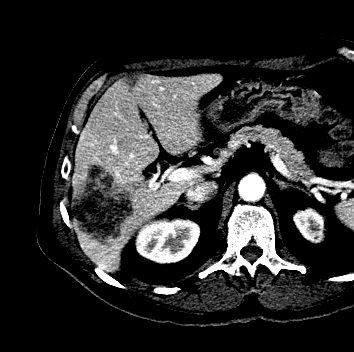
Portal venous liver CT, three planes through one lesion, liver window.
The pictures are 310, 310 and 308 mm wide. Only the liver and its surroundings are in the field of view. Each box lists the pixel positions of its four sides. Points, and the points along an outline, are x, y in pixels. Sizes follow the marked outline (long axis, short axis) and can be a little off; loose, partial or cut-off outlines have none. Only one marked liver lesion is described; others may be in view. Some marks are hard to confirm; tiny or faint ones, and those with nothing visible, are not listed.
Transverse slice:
This slice shows a hypoattenuating mass in the right hepatic lobe, about 68 x 54 mm. It is hypoattenuating to the liver parenchyma by about 75 HU (45 versus 120 HU). It enhances only in part, measuring from about 20 to 85 HU. It lies within left=71, top=165, right=132, bottom=241.
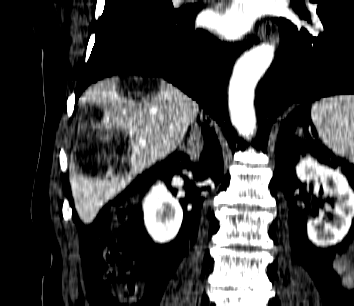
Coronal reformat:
74 x 57 mm. Position: left=71, top=103, right=132, bottom=179.
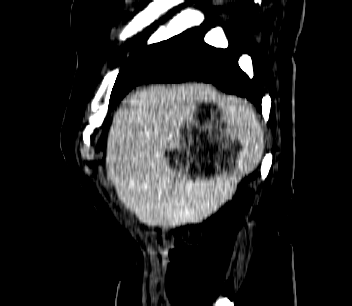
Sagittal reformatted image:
70 x 62 mm. It lies within left=165, top=103, right=241, bottom=179.
IMPRESSION: The lesion spans 56 mm transverse, 69 mm anteroposterior and 70 mm craniocaudal, volume about 100 mL.